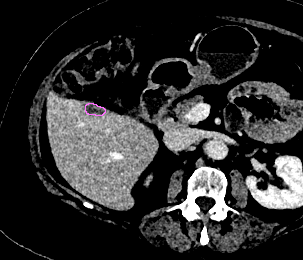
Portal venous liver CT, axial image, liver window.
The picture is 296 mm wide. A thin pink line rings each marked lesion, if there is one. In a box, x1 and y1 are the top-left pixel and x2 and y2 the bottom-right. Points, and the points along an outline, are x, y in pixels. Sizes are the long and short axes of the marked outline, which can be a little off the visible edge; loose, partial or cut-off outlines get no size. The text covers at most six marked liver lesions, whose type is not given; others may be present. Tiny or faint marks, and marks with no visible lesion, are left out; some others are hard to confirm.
Description: This slice shows a hypoattenuating, poorly enhancing lesion in the right lobe, subcapsular, about 19 by 10 mm. It measures about 45 HU against about 95 HU in the liver around it.
Impression: Hypoattenuating, poorly enhancing lesion in the right lobe, 1.9 cm on this slice.